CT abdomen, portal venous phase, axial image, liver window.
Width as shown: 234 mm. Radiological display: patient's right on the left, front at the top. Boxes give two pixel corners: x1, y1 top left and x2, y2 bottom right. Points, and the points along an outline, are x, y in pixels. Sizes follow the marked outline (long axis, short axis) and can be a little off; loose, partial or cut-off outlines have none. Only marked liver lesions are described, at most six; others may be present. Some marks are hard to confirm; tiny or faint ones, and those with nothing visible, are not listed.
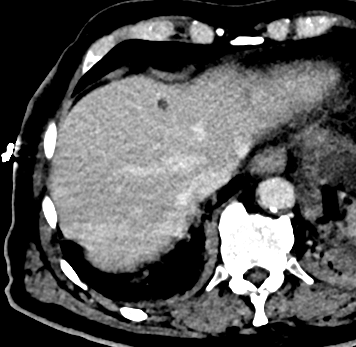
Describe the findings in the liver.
Hypoattenuating lesion in the liver, about 8 mm. At this size it is too small to characterize.
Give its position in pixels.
Its outline runs through 160,99 164,99 166,101 166,108 162,109 158,106 158,101.